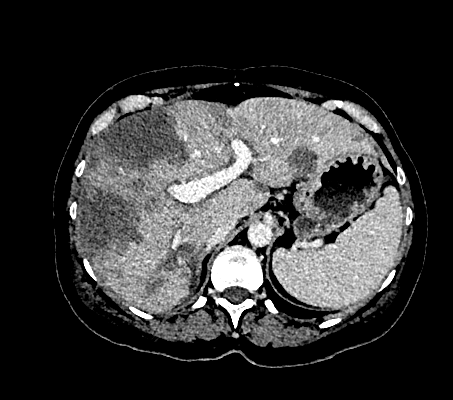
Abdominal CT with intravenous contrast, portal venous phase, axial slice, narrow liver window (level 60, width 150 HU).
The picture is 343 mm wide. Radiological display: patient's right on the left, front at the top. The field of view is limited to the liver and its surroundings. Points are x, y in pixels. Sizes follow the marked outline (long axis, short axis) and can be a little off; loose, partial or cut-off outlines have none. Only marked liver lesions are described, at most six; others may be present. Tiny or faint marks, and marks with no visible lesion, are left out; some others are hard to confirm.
Description: This slice shows six marked areas, which belong to five liver lesions. (1a) Large hypoattenuating, poorly enhancing part mainly in the right lobe, at (108, 222). (1b) Hypoattenuating, poorly enhancing part, in the liver, at (184, 257). (2) Rounded hypoattenuating, poorly enhancing lesion, 26 by 23 mm, in the left hepatic lobe, at (303, 162). (3) Hypoattenuating lesion in the right hepatic lobe, toward the back, at (151, 286). (4) Faintly hypoattenuating lesion in the left liver lobe, at (223, 120). (5) Hypoattenuating lesion in the liver, at (259, 186). Part 1a measures about 40 HU against about 75 HU in the liver around it. It could be a cluster of lesions or two adjacent lesions that have merged.
IMPRESSION: Multiple liver lesions in both lobes. All are hypoattenuating to the liver.